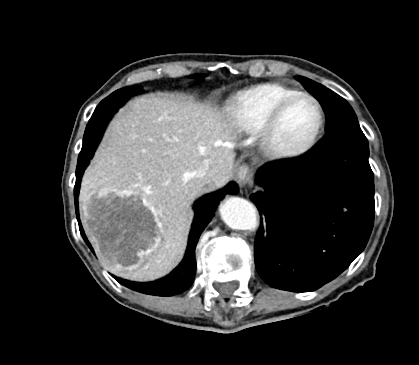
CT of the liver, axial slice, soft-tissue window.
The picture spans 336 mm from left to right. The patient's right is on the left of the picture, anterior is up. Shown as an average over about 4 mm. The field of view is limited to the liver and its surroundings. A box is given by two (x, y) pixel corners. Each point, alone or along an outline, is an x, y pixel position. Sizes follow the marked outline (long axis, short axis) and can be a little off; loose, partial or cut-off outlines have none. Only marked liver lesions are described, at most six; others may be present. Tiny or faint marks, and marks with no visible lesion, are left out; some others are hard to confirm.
Description: This slice shows a large hypoattenuating lesion in the right liver lobe. It measures about 50 HU against about 130 HU in the liver around it. It is well circumscribed. Location on the image: (123, 228).
IMPRESSION: Large hypoattenuating lesion in the right liver lobe.